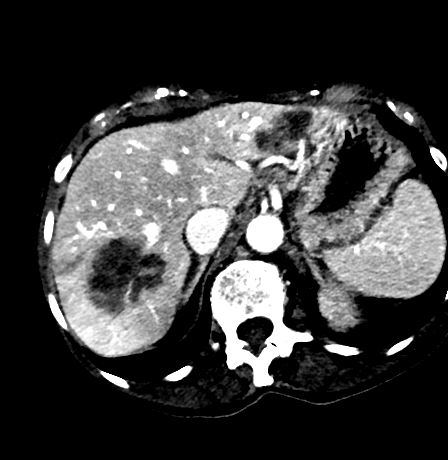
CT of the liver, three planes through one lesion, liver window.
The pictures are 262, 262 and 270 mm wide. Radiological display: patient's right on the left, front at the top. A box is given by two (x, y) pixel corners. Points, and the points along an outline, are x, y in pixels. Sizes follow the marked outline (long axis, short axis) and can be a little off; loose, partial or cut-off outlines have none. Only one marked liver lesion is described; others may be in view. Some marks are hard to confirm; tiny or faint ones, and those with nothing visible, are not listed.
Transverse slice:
This slice shows a hypoattenuating mass in the left liver lobe, about 37 by 20 mm. Its attenuation is about 70 HU; the adjacent liver is about 140 HU. Its attenuation is heterogeneous, from about 40 to 110 HU. It is well defined. Position: (255, 110)-(310, 154).
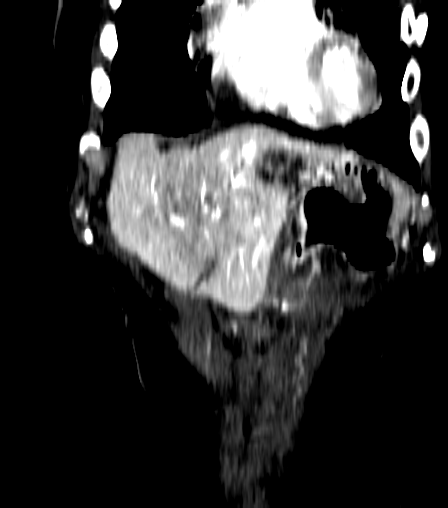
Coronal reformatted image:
32 by 28 mm. Position: (256, 145)-(306, 191).
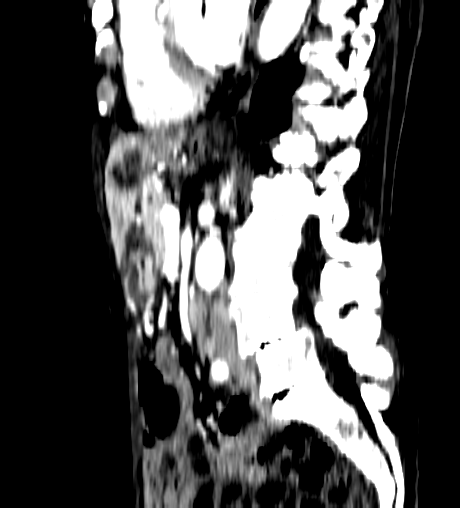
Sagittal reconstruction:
27 by 22 mm. Location on the image: (110, 149)-(150, 191).
IMPRESSION: The lesion is 3.4 x 2.8 x 2.8 cm in extent (transverse x anteroposterior x craniocaudal), about 10 mL.